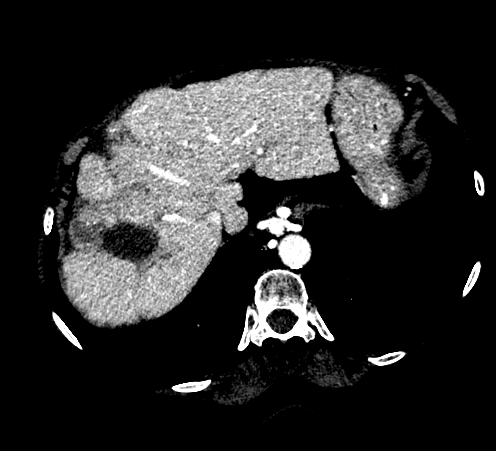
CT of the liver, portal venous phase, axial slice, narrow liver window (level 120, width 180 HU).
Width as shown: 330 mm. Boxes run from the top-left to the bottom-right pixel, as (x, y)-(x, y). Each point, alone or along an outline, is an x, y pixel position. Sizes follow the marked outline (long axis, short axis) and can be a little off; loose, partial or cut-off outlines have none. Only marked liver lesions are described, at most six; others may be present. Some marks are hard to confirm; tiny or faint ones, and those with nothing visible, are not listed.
Description: There is a hypoattenuating lesion in the right hepatic lobe, measuring about 60 by 25 mm. It is hypoattenuating to the liver parenchyma by about 90 HU (50 versus 140 HU). It enhances only in part. Location on the image: (71, 219)-(158, 262).
IMPRESSION: Hypoattenuating lesion in the right hepatic lobe, 6.0 cm on this slice.